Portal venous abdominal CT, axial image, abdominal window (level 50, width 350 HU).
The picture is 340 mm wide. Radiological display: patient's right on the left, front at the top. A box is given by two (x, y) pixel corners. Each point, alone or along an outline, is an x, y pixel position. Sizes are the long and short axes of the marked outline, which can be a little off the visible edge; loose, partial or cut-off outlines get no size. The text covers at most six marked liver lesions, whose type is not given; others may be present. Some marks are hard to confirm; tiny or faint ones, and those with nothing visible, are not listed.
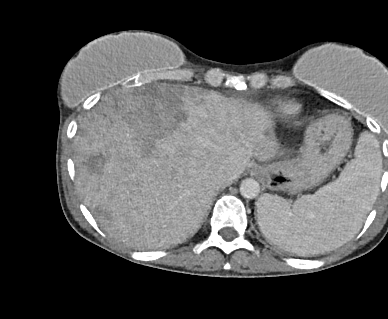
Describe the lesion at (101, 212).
Oval hypoattenuating, poorly enhancing lesion in the right hepatic lobe, about 13 x 8 mm. It measures about 55 HU against about 85 HU in the liver around it.
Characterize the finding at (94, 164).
Ovoid poorly enhancing, hypoattenuating focal lesion in the right hepatic lobe, about 24 x 18 mm. It is hypoattenuating to the liver parenchyma by about 40 HU (45 versus 85 HU).
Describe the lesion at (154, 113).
Large lobulated hypoattenuating mass in the liver. It measures about 60 HU against about 90 HU in the liver around it. It may consist of adjoining lesions.